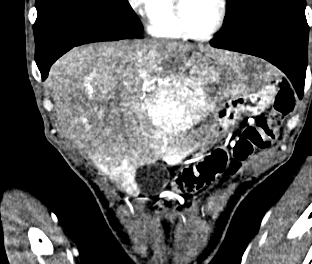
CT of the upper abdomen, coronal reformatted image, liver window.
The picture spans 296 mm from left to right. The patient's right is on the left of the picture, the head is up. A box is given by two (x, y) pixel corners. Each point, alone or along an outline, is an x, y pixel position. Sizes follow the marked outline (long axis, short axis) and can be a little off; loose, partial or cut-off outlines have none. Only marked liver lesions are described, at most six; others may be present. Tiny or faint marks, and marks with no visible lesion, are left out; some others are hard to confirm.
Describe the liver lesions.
Large hypoattenuating lesion in the left lobe, subcapsular.
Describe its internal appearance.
Its attenuation is about 65 HU; the adjacent liver is about 95 HU. Its outline is notched, as when neighboring lesions touch.
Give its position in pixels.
Position: (251, 74).